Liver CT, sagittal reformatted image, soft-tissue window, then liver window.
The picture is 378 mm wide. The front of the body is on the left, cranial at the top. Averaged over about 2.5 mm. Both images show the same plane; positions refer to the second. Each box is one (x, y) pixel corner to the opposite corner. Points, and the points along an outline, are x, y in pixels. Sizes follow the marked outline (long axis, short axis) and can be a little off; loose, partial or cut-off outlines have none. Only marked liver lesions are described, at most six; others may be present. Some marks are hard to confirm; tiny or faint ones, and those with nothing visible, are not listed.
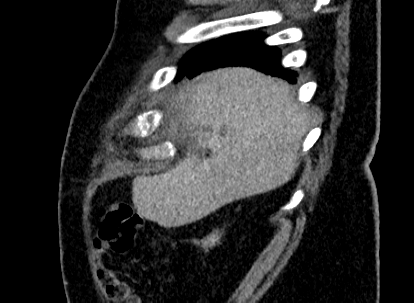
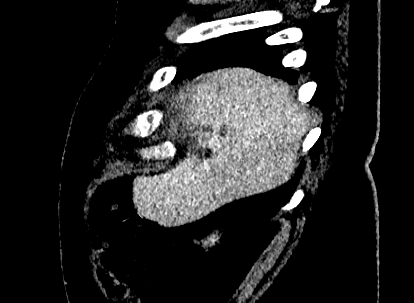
This plane shows at least two marked liver lesions. (1) Hypoattenuating focal lesion, 10 by 8 mm, in the right lobe, outline 204,149 210,149 209,156 201,154 201,151. (2) Ovoid hypoattenuating lesion, in the right lobe, at (222, 133). Only its margin lies in this plane. Lesion 1 measures about 0 HU against about 75 HU in the liver around it.